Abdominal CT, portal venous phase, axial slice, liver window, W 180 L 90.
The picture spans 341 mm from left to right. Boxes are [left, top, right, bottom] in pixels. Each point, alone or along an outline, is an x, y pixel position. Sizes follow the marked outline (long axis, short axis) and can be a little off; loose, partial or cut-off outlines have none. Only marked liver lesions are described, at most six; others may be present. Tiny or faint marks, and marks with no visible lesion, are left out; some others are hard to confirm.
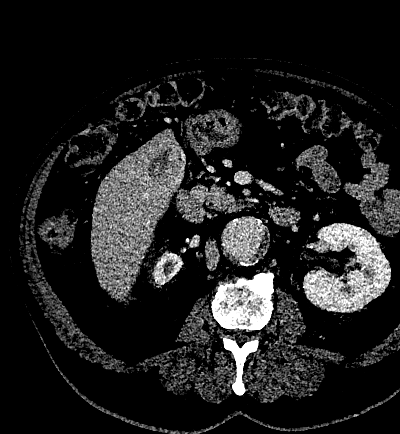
FINDINGS: This slice shows a hypoattenuating mass lesion in the liver. Its attenuation is about 75 HU; the adjacent liver is about 95 HU. Location on the image: (167, 165).
Summary: Hypoattenuating mass lesion in the liver.